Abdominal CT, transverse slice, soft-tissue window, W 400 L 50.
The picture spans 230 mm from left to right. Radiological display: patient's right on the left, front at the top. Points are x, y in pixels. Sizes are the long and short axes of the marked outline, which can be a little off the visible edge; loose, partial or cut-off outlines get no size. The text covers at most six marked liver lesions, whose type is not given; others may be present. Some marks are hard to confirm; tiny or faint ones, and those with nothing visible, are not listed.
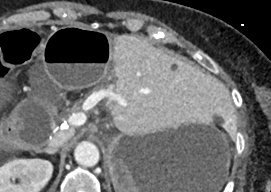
This slice shows two marked liver lesions. (1) Ovoid hypoattenuating focal lesion, 1.1 x 0.7 cm, in the liver, at (216, 119). (2) Hypoattenuating lesion, 0.6 cm, in the liver, at (174, 66). At this size, lesion 2 is too small to characterize. Lesion 1 is hypoattenuating to the liver parenchyma by about 115 HU (5 versus 120 HU). It is well defined.